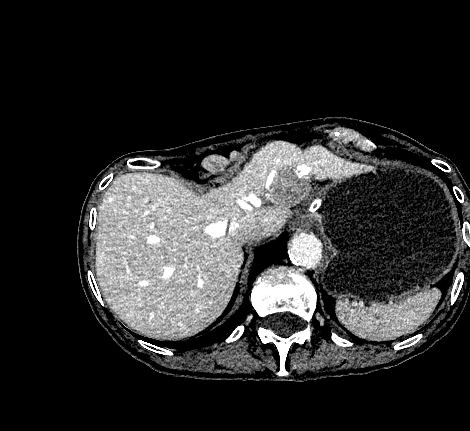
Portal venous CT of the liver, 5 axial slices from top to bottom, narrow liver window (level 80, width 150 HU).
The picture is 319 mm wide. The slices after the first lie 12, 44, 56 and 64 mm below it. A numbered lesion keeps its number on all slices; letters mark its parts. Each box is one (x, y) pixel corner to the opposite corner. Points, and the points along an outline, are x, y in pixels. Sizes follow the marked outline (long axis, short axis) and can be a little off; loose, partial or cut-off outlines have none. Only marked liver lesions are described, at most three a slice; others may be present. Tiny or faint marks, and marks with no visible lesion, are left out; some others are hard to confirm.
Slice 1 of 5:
(1) A round hypoattenuating focal lesion is seen in the liver; it measures about 28 x 27 mm on this slice. Its attenuation is about 85 HU; the adjacent liver is about 115 HU. It lies within (270, 166) to (307, 205).
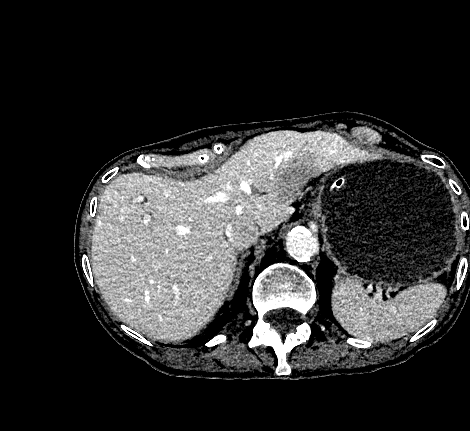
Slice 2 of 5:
(1) A hypoattenuating mass is seen mostly in the left hepatic lobe; it measures about 37 x 24 mm on this slice. It is hypoattenuating to the liver parenchyma by about 30 HU (85 versus 115 HU). It lies within (275, 155) to (315, 201).
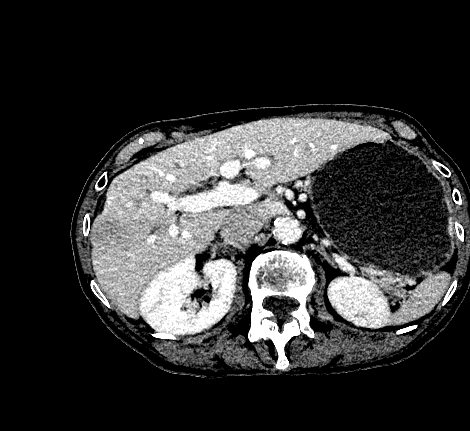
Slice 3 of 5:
(2) A faintly hypoattenuating focal lesion is seen in the right liver lobe. It is larger on the slices below. Its attenuation is about 90 HU; the adjacent liver is about 105 HU. Position: (108, 230).
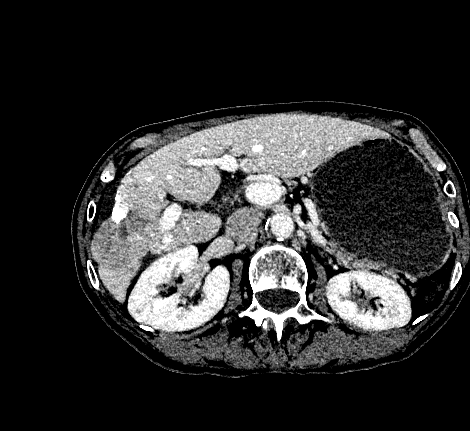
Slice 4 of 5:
(2) This slice shows a hypoattenuating lesion in the right liver lobe. Its attenuation is about 85 HU; the adjacent liver is about 110 HU. It contains markedly hyperattenuating material (over 500 HU) at (120, 216). Location on the image: (116, 241).
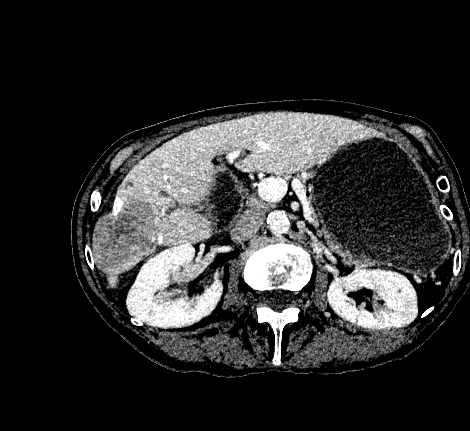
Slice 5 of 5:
(2) This slice shows an ovoid hypoattenuating mass in the right hepatic lobe, about 50 x 36 mm. It is hypoattenuating to the liver parenchyma by about 30 HU (80 versus 110 HU). Location on the image: (95, 198) to (156, 262).
Conclusion: The scan holds two marked liver lesions.